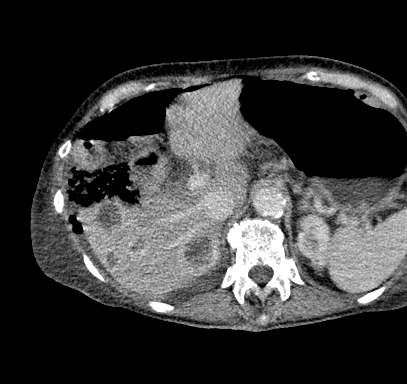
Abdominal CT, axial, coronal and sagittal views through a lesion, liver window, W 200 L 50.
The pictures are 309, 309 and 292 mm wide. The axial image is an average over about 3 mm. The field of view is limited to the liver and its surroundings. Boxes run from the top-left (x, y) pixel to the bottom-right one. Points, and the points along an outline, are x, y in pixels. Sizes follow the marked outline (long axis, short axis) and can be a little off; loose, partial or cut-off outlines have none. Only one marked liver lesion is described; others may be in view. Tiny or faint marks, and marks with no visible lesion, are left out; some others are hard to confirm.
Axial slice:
There is a round hypoattenuating focal lesion mainly in the right lobe, measuring about 24 x 23 mm. Its attenuation is about 35 HU; the adjacent liver is about 70 HU. It lies within (185, 236) to (212, 265).
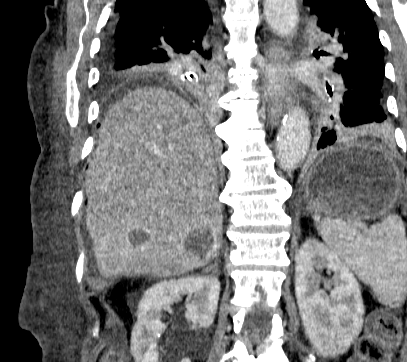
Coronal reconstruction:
24 x 23 mm. Its bounding box is (185, 228) to (213, 258).
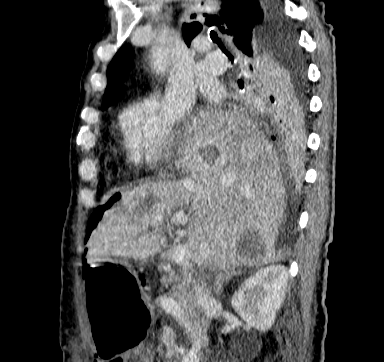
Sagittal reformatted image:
25 x 23 mm. Its bounding box is (236, 228) to (265, 258).
Conclusion: The lesion spans 22 mm transverse, 23 mm anteroposterior and 24 mm craniocaudal, volume about 6.5 mL.